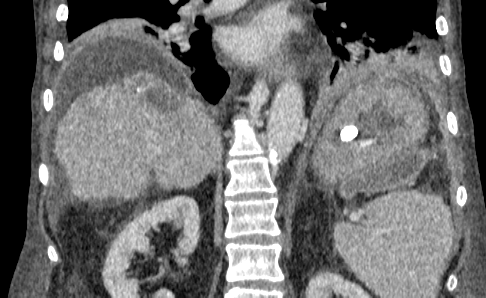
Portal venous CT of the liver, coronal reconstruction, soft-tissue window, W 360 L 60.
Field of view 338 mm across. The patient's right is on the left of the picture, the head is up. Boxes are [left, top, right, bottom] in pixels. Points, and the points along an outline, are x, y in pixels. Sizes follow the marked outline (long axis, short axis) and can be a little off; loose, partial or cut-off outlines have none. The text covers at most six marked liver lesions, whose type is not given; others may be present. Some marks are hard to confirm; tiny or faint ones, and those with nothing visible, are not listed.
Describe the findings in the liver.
There is a hypoattenuating lesion in the right lobe.
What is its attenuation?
Its attenuation is about 55 HU; the adjacent liver is about 95 HU. It is partially enhancing, ranging from about 25 to 105 HU.
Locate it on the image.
Location on the image: (165, 99).